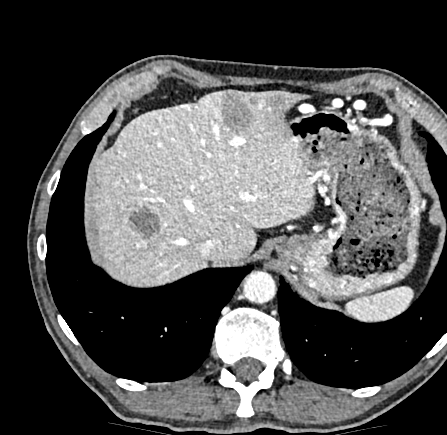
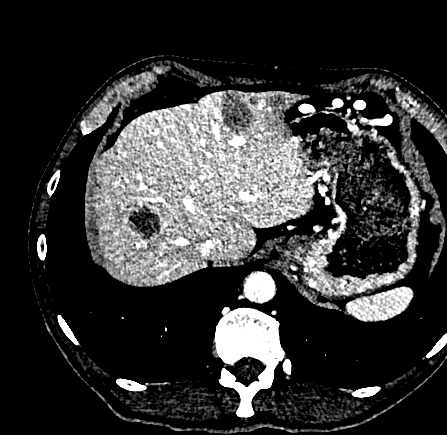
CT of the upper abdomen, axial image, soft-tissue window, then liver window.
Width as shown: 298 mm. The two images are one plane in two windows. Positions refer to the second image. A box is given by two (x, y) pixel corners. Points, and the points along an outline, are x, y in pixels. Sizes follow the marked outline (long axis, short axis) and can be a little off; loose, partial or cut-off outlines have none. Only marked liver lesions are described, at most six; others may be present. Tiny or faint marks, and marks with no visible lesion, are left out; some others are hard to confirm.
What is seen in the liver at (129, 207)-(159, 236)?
Hypoattenuating lesion mostly in the right hepatic lobe, about 22 by 17 mm. Its attenuation is about 45 HU; the adjacent liver is about 135 HU. It is well circumscribed.
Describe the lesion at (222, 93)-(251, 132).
Ovoid hypoattenuating lesion in the left hepatic lobe, about 28 by 20 mm. It is hypoattenuating to the liver parenchyma by about 60 HU (85 versus 145 HU).
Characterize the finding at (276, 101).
Hypoattenuating lesion in the left hepatic lobe.